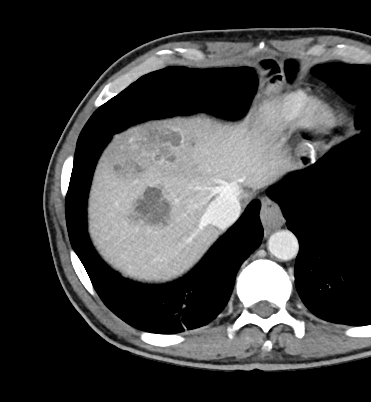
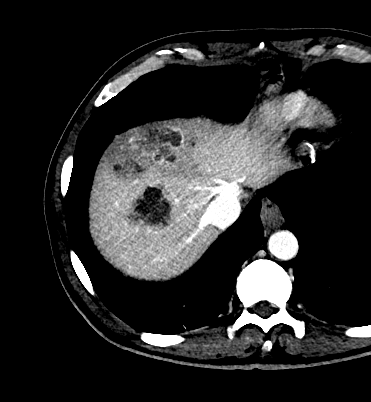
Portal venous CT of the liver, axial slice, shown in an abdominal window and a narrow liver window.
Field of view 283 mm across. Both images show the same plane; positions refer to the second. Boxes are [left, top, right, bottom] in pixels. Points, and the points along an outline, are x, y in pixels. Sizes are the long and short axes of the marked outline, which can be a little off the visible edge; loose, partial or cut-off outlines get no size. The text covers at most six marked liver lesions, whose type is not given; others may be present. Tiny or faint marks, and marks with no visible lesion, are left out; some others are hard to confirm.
Description: Two focal liver lesions are marked on this slice. (1) Hypoattenuating mass lesion, mainly in the right lobe, at (135, 153). (2) 32 by 30 mm round hypoattenuating, poorly enhancing mass lesion in the right hepatic lobe, within [130, 188, 170, 225]. Lesion 1's attenuation is about 85 HU; the adjacent liver is about 110 HU. It enhances unevenly, from about 55 to 110 HU.
Impression: Multiple liver lesions in the right lobe.